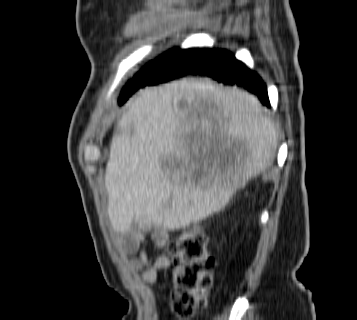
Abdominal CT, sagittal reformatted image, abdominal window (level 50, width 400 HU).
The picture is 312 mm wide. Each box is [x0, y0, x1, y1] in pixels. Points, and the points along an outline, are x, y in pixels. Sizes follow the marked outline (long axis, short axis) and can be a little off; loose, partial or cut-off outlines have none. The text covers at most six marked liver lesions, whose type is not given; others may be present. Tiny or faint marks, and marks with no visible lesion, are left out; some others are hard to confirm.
Findings: This plane shows two marked liver lesions. (1) Hypoattenuating mass lesion in the right hepatic lobe, 91 by 77 mm overall, outline 195,94 205,94 223,106 230,117 229,133 233,137 245,137 248,140 251,153 240,179 233,188 218,188 217,185 206,190 174,188 160,168 160,154 173,150 173,134 181,116 176,103 178,100 191,100. (2) Hypoattenuating focal lesion, 10 by 10 mm, in the right hepatic lobe, anteriorly, outline 126,126 133,126 134,133 132,134 132,136 129,136 128,133 124,133 123,129 125,129. Lesion 1 measures about 55 HU against about 105 HU in the liver around it. It is heterogeneous, ranging from about 25 to 85 HU. Its outline is notched, as when neighboring lesions touch.
Conclusion: Multiple liver lesions in the right lobe, up to 9.1 cm here.